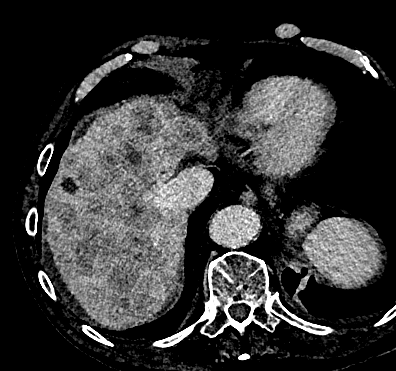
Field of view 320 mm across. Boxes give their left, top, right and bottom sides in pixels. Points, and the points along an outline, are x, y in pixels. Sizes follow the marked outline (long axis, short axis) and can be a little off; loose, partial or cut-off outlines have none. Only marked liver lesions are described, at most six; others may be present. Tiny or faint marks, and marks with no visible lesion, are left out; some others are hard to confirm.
Liver CT with intravenous contrast, portal venous phase, axial slice, narrow liver window (level 80, width 180 HU).
{"findings": "There are at least six marked areas on this slice; they are parts of at least two liver lesions. (1a) Large hypoattenuating part, in the right hepatic lobe, at (135, 267). (1b) Hypoattenuating part, 6.5 x 3.2 cm overall, in the liver, outline (144, 104) (152, 104) (162, 111) (159, 137) (152, 141) (137, 138) (140, 146) (147, 154) (144, 164) (137, 169) (130, 169) (120, 164) (111, 167) (105, 166) (102, 163) (102, 158) (106, 154) (114, 154) (124, 141) (137, 138) (133, 130) (134, 119) (131, 110) (136, 105). (1c) Slightly hypoattenuating part in the right lobe, at (101, 184). (1d) 1.6 x 1.3 cm round hypoattenuating part in the right liver lobe, outline (66, 177) (74, 179) (78, 184) (78, 189) (74, 194) (67, 193) (63, 190) (61, 186) (62, 180). (1e) 1.6 x 1.1 cm oval hypoattenuating part in the liver, outline (186, 125) (194, 126) (198, 130) (199, 134) (196, 138) (189, 139) (182, 136) (181, 130). (2) Hypoattenuating focal lesion in the right lobe, at (55, 237).", "appearance": "Part 1a is hypoattenuating to the liver parenchyma by about 20 HU (70 versus 90 HU). Its outline is notched, as when neighboring lesions touch.", "impression": "Multiple liver lesions. All are hypoattenuating to the liver."}